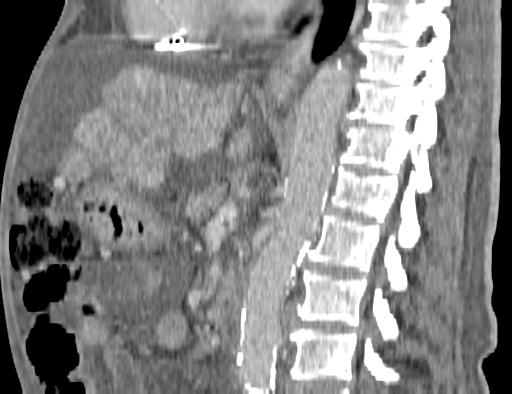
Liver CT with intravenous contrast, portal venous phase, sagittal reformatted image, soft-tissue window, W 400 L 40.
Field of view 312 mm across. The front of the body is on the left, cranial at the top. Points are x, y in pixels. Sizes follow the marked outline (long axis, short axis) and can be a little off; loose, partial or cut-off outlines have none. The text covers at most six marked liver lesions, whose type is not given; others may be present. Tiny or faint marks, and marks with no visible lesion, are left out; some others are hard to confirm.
On this image: This plane shows a large lesion in the left liver lobe. It lies at (129, 127).
IMPRESSION: Large lesion in the left liver lobe on this plane.